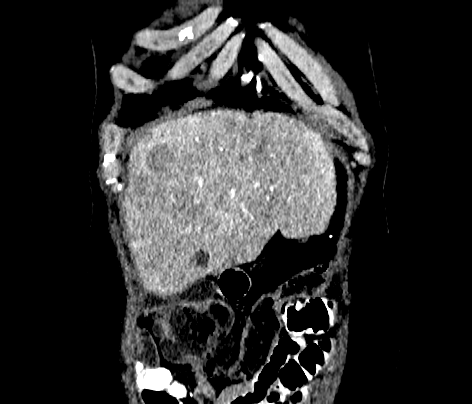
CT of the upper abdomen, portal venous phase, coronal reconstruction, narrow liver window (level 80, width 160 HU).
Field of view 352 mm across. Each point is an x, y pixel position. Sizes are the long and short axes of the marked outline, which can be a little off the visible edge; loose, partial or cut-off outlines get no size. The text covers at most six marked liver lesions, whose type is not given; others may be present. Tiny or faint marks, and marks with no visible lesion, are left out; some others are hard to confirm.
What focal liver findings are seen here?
At least four marked liver lesions are seen on this plane. (1) Faintly hypoattenuating lesion, in the left liver lobe, at (186, 208). (2) 2.2 x 1.9 cm hypoattenuating lesion in the liver, at (159, 157). (3) 1.4 x 1.1 cm hypoattenuating lesion in the left lobe, at (201, 257). (4) Slightly hypoattenuating lesion, in the left liver lobe, at (259, 143).
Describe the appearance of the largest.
Lesion 1's attenuation is about 90 HU; the adjacent liver is about 105 HU.